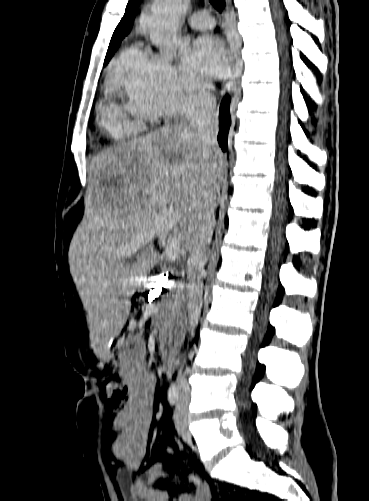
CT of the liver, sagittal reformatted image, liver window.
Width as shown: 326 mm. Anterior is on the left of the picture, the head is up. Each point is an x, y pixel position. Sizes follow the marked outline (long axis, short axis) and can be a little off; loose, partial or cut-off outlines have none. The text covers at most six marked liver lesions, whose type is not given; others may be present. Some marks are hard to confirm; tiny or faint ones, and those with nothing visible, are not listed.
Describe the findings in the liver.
This plane shows at least two marked liver lesions. (1) Mildly hypoattenuating mass, 6.5 x 6.0 cm, in the left hepatic lobe, at (119, 180). (2) Slightly hypoattenuating mass lesion in the liver, at (171, 148). Only its margin lies in this plane.
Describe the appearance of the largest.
Lesion 1's attenuation is about 70 HU; the adjacent liver is about 85 HU.